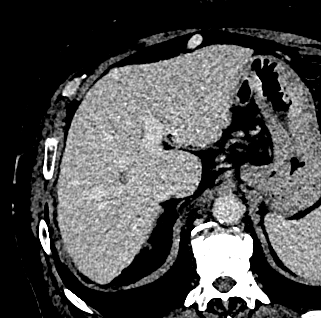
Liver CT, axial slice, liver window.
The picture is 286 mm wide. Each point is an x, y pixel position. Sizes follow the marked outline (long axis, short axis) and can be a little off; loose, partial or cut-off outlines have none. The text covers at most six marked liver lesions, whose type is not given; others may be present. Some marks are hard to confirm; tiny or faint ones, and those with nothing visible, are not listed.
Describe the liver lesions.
This slice shows a hypoattenuating lesion in the right hepatic lobe. This slice passes near its lower end.
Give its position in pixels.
It lies at (122, 174).